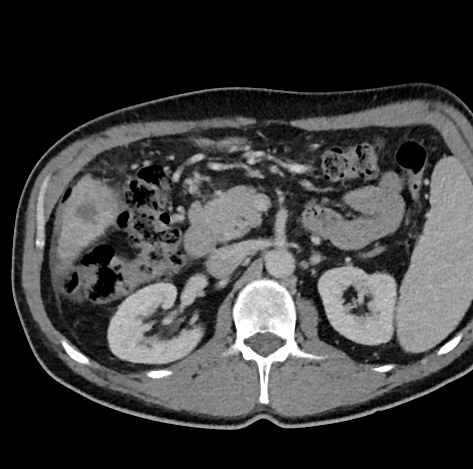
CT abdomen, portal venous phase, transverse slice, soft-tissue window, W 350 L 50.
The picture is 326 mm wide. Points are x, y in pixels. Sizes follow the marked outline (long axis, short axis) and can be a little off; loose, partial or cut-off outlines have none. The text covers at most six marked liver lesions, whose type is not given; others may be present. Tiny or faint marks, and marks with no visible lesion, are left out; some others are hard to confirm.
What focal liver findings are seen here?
This slice shows a rounded poorly enhancing, hypoattenuating lesion in the right liver lobe. This slice passes near its lower end.
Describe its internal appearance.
It measures about 35 HU against about 75 HU in the liver around it.
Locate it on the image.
It lies at (88, 212).